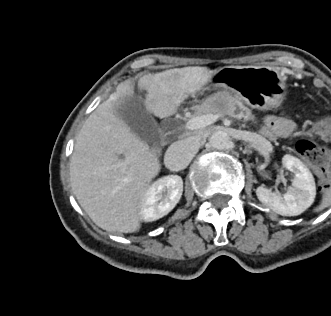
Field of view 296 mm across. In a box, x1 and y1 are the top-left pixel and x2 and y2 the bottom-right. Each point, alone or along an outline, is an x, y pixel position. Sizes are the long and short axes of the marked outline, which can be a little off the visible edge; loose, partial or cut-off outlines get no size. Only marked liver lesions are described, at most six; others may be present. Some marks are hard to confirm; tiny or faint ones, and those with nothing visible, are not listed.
CT abdomen, portal venous phase, transverse slice, soft-tissue window, W 350 L 50.
On this image: Hypoattenuating lesion in the right lobe. This slice passes near its upper end. It lies at (122, 156).
Conclusion: Hypoattenuating lesion in the right lobe on this slice.